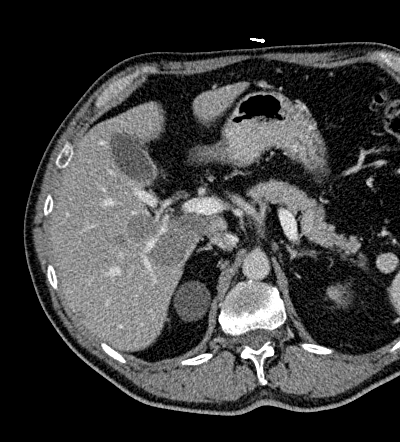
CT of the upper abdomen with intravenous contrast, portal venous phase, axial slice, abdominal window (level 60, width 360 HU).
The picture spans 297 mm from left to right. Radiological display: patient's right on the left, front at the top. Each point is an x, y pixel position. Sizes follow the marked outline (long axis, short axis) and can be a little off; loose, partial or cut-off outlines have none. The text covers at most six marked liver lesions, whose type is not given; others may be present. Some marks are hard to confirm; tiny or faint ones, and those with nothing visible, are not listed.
One marked liver lesion appears as at least two separate parts on this slice. (1a) Hypoattenuating part mostly in the right hepatic lobe, at (168, 248). (1b) Hypoattenuating part, 8 mm, in the right liver lobe, at (121, 240). Part 1a is hypoattenuating to the liver parenchyma by about 30 HU (55 versus 85 HU).